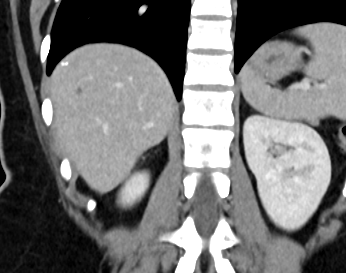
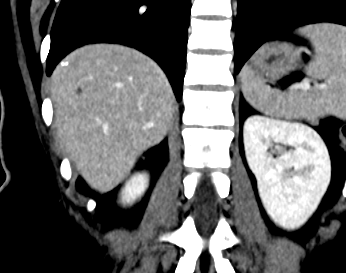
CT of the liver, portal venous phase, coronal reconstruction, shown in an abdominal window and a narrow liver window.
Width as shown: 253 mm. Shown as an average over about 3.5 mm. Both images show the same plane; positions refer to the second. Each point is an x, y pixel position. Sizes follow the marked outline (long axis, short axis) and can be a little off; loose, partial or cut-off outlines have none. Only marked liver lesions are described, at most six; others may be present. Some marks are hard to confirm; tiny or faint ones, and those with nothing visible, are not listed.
Two focal liver lesions are marked on this plane. (1) Hyperattenuating lesion, 8 by 5 mm, in the right lobe, abutting the liver capsule, at (62, 63). (2) Hypoattenuating lesion, 5 by 3 mm, in the right hepatic lobe, at (78, 90). Both are too small to characterize.